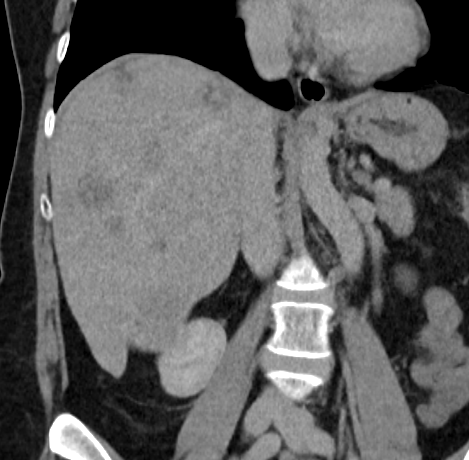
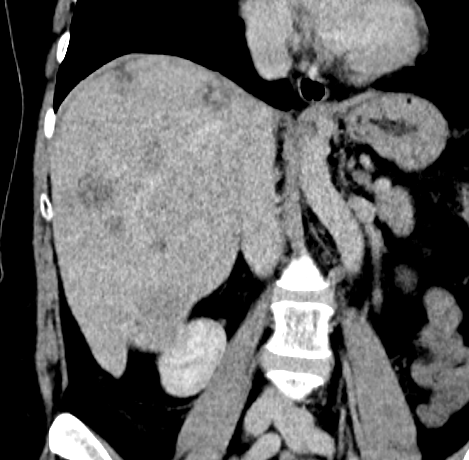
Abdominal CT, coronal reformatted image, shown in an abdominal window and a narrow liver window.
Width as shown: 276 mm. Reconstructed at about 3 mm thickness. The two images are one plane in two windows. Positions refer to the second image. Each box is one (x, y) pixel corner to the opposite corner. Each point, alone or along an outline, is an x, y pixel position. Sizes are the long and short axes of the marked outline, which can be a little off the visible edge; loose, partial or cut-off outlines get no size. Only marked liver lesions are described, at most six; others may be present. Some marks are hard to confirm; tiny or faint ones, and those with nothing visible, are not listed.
Description: This plane shows at least six marked areas, which belong to at least five liver lesions. (1a) Mildly hypoattenuating part, in the right lobe, at (160, 313). Only its margin lies in this plane. (2) Hypoattenuating mass lesion in the right lobe, at (91, 192). (3) 22 by 17 mm hypoattenuating focal lesion in the liver, within (200, 82) to (236, 109). (4) Hypoattenuating lesion, in the right liver lobe, at (121, 74). (1b) Rounded hypoattenuating part, in the right hepatic lobe, at (114, 225). This plane passes near its edge. (5) Hypoattenuating lesion, 7 mm, in the right liver lobe, within (155, 240) to (166, 249). Lesion 5 is too small to characterize. Part 1a is hypoattenuating to the liver parenchyma by about 15 HU (65 versus 80 HU).
IMPRESSION: Multiple liver lesions. All are hypoattenuating to the liver.